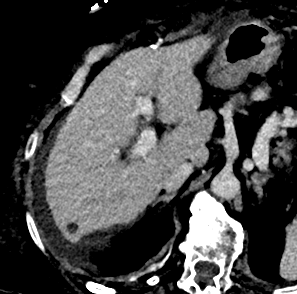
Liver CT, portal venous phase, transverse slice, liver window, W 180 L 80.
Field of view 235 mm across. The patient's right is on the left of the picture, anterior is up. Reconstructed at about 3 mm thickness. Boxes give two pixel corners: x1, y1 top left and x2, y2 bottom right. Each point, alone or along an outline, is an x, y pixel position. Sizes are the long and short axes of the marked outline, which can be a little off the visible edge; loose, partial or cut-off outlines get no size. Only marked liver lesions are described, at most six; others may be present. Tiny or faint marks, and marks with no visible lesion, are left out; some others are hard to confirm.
Description: Hypoattenuating lesion in the right liver lobe, about 1.0 x 0.9 cm. It is hypoattenuating to the liver parenchyma by about 65 HU (25 versus 90 HU). It is well defined. Outline: 69,223 75,223 78,226 77,230 74,233 69,233 67,231 66,226.
IMPRESSION: Hypoattenuating lesion in the right liver lobe, 1.0 cm on this slice.